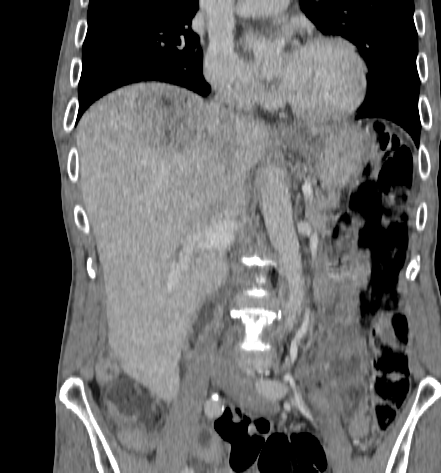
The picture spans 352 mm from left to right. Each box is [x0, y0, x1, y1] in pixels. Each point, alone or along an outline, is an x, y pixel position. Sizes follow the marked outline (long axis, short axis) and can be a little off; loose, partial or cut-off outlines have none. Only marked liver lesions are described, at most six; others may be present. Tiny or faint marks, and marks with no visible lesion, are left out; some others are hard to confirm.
Portal venous liver CT, coronal reformat, soft-tissue window, W 360 L 60.
- Findings: This plane shows two marked liver lesions. (1) Hypoattenuating mass lesion, 6.1 x 5.5 cm, mostly in the right hepatic lobe, subcapsular, within [134, 88, 205, 154]. (2) Hypoattenuating lesion in the liver, at (212, 211). This plane passes near its edge.
- Appearance: Lesion 1 measures about 70 HU against about 100 HU in the liver around it.
- Impression: Multiple liver lesions, up to 6.1 cm here.